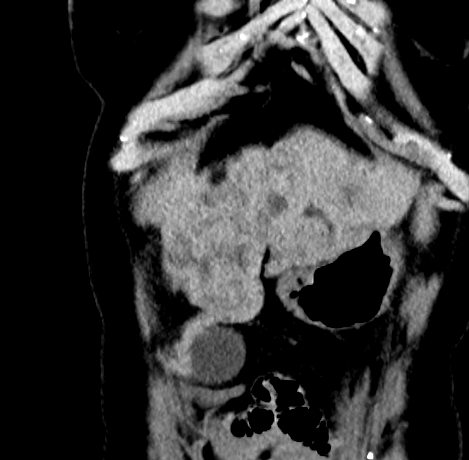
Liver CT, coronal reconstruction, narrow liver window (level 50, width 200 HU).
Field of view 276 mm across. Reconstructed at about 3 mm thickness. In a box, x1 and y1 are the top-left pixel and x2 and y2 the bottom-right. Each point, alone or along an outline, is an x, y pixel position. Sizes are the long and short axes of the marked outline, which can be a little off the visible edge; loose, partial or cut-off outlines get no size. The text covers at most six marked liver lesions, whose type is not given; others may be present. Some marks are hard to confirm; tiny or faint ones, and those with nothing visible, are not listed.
Description: This plane shows at least three marked liver lesions. (1) Large heterogeneous lesion, in the liver, at (217, 243). (2) Hypoattenuating lesion in the left lobe, at (350, 190). (3) Hypoattenuating lesion, in the left liver lobe, at (275, 166). Lesion 1's outline is notched, as when neighboring lesions touch.
Summary: Multiple liver lesions.